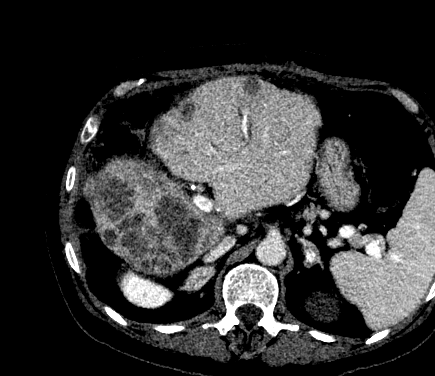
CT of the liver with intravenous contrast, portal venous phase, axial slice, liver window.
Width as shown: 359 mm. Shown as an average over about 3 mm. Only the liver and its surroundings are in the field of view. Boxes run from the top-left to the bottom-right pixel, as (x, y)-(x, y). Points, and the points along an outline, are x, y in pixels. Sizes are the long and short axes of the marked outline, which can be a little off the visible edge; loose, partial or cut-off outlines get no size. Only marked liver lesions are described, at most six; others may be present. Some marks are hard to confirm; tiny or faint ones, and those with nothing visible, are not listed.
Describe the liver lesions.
Three focal liver lesions are marked on this slice. (1) Large hypoattenuating mass lesion, mainly in the right lobe, at (165, 242). It is larger on the slices above. (2) 16 by 13 mm hypoattenuating focal lesion in the left lobe, within (179, 102)-(194, 120). (3) 15 by 14 mm hypoattenuating lesion in the left hepatic lobe, within (243, 77)-(260, 94).
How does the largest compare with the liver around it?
Lesion 1 is hypoattenuating to the liver parenchyma by about 40 HU (65 versus 105 HU). It shows heterogeneous contrast enhancement, from about 40 to 100 HU. It may consist of adjoining lesions.